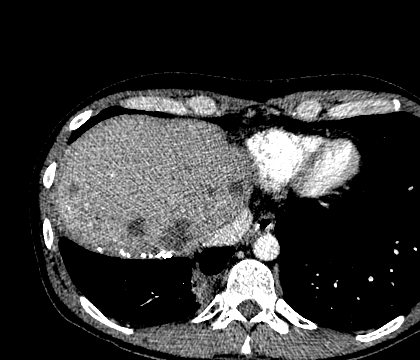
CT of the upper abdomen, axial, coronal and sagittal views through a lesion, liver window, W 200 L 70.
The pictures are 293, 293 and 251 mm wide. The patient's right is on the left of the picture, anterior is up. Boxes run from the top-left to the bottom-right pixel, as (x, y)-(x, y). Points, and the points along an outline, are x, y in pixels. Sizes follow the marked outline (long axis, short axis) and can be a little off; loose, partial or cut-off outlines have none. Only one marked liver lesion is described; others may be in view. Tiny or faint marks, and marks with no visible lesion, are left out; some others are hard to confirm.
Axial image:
There is an oval hypoattenuating focal lesion in the right hepatic lobe, posteriorly, measuring about 26 x 19 mm. Its attenuation is about 40 HU; the adjacent liver is about 80 HU. It lies within (159, 219)-(191, 251).
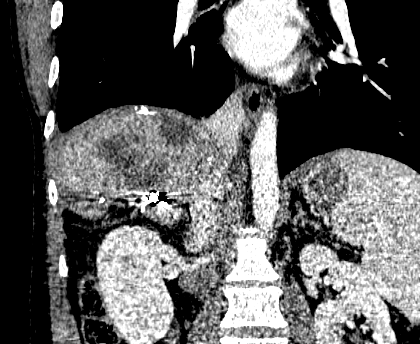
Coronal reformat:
27 x 22 mm. Position: (159, 112)-(191, 145).
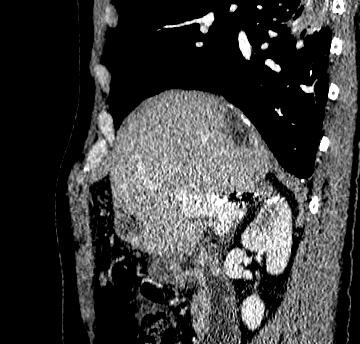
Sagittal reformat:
30 x 18 mm. Its bounding box is (222, 109)-(251, 147).
Conclusion: The lesion spans 24 mm transverse, 23 mm anteroposterior and 29 mm craniocaudal, volume about 6.4 mL.